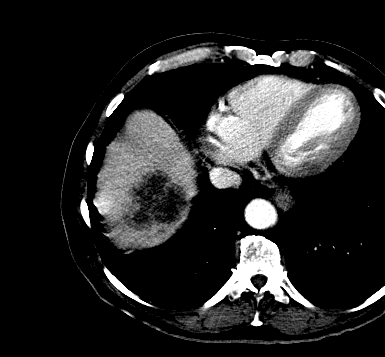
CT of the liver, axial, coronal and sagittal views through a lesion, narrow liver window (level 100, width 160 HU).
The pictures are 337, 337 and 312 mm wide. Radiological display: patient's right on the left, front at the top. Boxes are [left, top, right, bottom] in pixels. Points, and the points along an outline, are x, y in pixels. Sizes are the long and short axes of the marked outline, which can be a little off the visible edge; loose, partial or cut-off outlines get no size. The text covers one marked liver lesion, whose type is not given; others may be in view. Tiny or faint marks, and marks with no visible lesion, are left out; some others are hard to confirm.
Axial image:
Hypoattenuating lesion in the right lobe, about 57 by 49 mm. It measures about 40 HU against about 105 HU in the liver around it. Its edge follows 157,170 162,171 167,174 175,183 182,187 185,192 186,203 180,213 179,218 175,221 168,223 156,222 147,227 139,228 134,227 128,223 126,218 126,213 130,202 130,190 140,181 144,175 149,172 153,172.
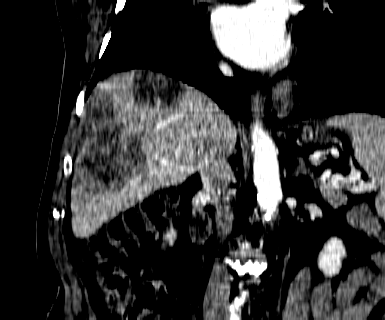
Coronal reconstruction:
50 by 37 mm. Outline: 137,69 162,71 163,74 170,74 171,77 176,77 177,80 180,80 186,90 179,108 165,110 164,108 151,108 150,105 138,105 130,90.
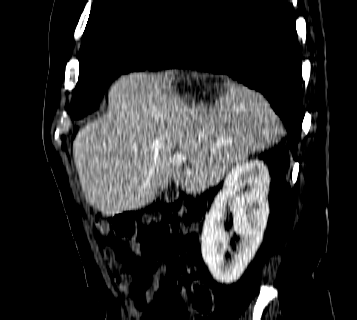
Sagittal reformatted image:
48 by 34 mm. Outline: 178,69 199,69 200,71 209,71 210,74 221,74 225,86 224,93 218,102 215,105 211,105 210,108 207,105 201,105 200,108 196,108 195,105 186,105 185,102 182,102 176,96 171,85 175,71.
Summary: The lesion is 5.4 x 5.2 x 3.8 cm in extent (transverse x anteroposterior x craniocaudal), about 47 mL.